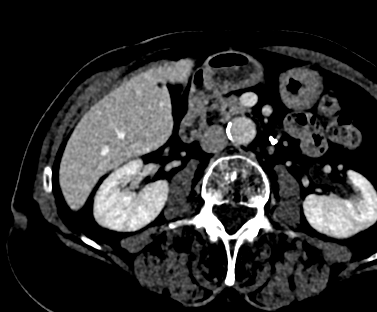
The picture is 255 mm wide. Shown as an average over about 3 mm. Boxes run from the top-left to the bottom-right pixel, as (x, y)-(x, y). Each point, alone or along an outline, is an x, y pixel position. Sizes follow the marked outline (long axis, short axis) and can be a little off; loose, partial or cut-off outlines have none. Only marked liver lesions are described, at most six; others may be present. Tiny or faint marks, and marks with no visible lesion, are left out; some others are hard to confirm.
Abdominal CT with intravenous contrast, portal venous phase, axial slice, liver window, W 180 L 100.
On this image: There is a hypoattenuating lesion in the liver, measuring about 0.5 cm. At this size it is too small to characterize. Location on the image: (156, 82)-(162, 88).
Impression: Hypoattenuating lesion in the liver, 5 mm on this slice.